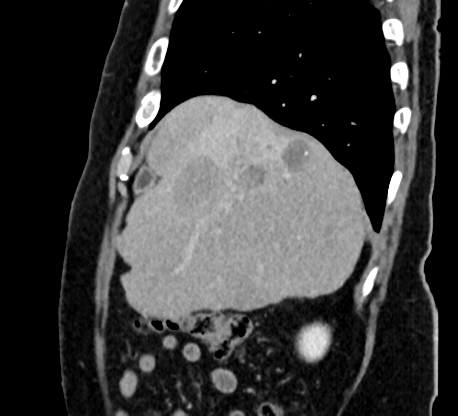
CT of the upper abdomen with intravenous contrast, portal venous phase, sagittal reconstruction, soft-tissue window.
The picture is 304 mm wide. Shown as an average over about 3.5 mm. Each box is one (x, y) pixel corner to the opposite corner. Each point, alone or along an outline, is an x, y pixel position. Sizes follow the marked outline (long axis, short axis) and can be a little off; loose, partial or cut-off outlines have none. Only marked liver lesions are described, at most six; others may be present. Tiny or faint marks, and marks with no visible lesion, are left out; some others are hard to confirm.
FINDINGS: At least three marked liver lesions are seen on this plane. (1) Hypoattenuating lesion, in the right lobe, at (198, 180). (2) Poorly enhancing, hypoattenuating focal lesion, 2.3 x 1.8 cm, in the right hepatic lobe, posteriorly, within (282, 139) to (309, 171). (3) 1.8 x 1.5 cm rounded hypoattenuating lesion in the right liver lobe, within (240, 164) to (265, 187). Lesion 1 measures about 85 HU against about 105 HU in the liver around it.
Conclusion: Multiple liver lesions in the right lobe. All are hypoattenuating to the liver.